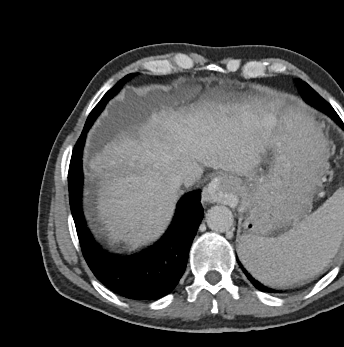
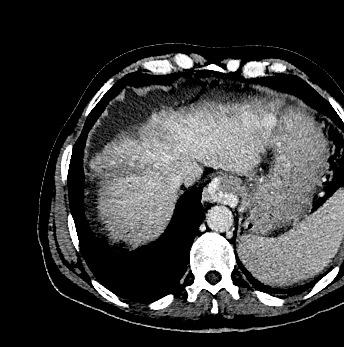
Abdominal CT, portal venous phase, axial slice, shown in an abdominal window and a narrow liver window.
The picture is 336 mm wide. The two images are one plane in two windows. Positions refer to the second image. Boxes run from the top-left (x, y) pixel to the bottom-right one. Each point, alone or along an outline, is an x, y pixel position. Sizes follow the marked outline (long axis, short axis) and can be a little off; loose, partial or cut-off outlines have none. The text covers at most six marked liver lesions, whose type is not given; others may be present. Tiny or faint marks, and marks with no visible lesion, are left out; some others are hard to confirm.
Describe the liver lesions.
Hypoattenuating lesion in the liver.
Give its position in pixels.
It lies at (134, 134).